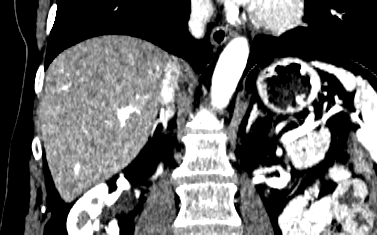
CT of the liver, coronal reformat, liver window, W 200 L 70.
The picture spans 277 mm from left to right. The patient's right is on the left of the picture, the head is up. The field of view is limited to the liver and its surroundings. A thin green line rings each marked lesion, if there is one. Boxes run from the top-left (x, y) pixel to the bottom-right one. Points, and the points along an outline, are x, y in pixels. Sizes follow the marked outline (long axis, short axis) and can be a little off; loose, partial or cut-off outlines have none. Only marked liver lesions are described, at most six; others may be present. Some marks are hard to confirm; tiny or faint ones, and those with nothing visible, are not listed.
No focal liver lesion is marked on this plane.